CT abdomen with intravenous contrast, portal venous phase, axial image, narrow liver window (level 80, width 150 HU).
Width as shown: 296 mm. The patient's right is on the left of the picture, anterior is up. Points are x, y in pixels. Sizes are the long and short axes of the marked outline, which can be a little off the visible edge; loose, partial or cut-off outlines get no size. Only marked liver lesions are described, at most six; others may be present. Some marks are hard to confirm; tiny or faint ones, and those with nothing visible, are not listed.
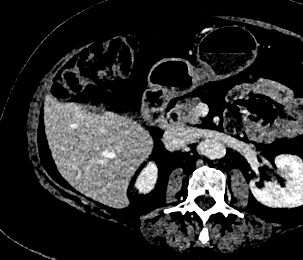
{"findings": "There is a hypoattenuating lesion in the right lobe. It is larger on the slices above.", "position": "(91, 109).", "impression": "Hypoattenuating lesion in the right lobe."}